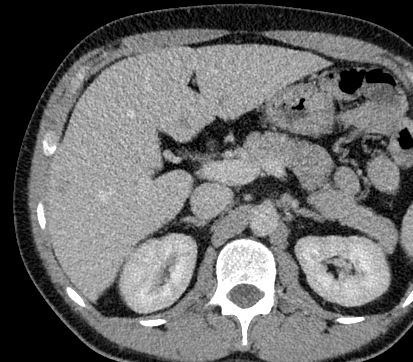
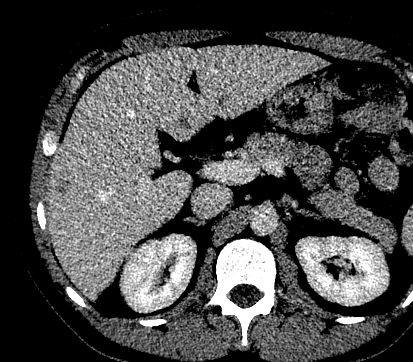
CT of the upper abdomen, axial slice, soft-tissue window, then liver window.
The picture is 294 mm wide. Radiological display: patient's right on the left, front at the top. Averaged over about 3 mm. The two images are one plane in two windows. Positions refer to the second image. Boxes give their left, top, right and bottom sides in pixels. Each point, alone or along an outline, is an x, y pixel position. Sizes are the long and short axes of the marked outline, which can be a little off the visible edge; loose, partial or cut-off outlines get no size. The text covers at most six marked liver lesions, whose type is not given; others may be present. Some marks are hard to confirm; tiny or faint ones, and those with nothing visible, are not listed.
{"findings": "Three marked liver lesions are seen on this slice. (1) Rounded hypoattenuating lesion, 11 by 10 mm, in the right lobe, within left=56, top=179, right=70, bottom=192. (2) Hypoattenuating lesion, 9 by 7 mm, in the left liver lobe, within left=217, top=96, right=227, bottom=106. (3) Hypoattenuating focal lesion in the liver, at (184, 123).", "appearance": "Lesion 1's attenuation is about 80 HU; the adjacent liver is about 100 HU.", "impression": "Multiple liver lesions in both lobes. All are hypoattenuating to the liver."}